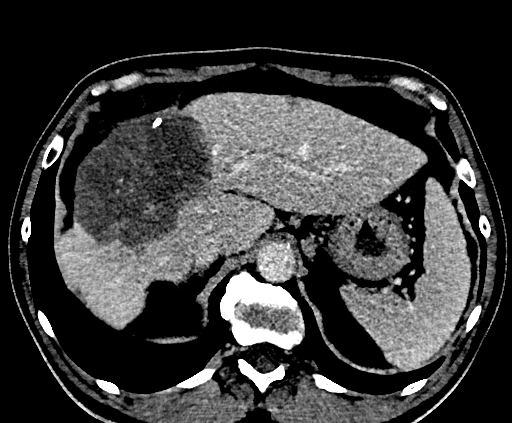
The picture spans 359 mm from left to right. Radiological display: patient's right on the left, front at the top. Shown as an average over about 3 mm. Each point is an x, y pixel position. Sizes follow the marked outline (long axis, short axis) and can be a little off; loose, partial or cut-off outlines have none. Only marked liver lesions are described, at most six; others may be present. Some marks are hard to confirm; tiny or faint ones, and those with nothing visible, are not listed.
Liver CT, portal venous phase, axial image, narrow liver window (level 80, width 150 HU).
This slice shows two marked liver lesions. (1) 11.0 x 7.8 cm oval hypoattenuating mass mostly in the right hepatic lobe, subcapsular, at (130, 189). (2) 0.7 cm hypoattenuating lesion in the left liver lobe, at (293, 103). At this size, lesion 2 is too small to characterize. Lesion 1's attenuation is about 40 HU; the adjacent liver is about 90 HU. It contains markedly hyperattenuating material (over 500 HU).